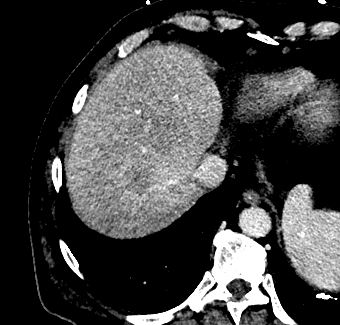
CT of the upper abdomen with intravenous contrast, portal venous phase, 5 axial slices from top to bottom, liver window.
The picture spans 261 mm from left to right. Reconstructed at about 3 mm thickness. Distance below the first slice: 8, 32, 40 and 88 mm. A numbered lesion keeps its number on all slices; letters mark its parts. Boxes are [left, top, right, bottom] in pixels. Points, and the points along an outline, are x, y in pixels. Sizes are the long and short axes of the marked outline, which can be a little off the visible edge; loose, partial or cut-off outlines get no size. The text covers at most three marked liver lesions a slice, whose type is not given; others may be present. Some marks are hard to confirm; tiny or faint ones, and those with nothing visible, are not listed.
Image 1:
(1) This slice shows a round hypoattenuating lesion in the right hepatic lobe, about 2.0 x 1.8 cm. Its attenuation is about 80 HU; the adjacent liver is about 105 HU. It lies within [129, 168, 149, 190].
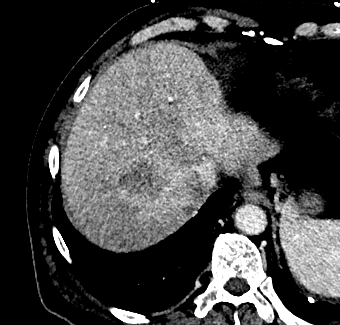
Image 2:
This slice shows four marked liver lesions. (1) 3.4 x 2.7 cm hypoattenuating mass lesion in the right lobe, within [119, 161, 163, 197]. (2) 1.9 x 1.3 cm oval hypoattenuating focal lesion in the liver, within [187, 179, 205, 201]. (3) Hypoattenuating focal lesion, in the liver, at (175, 142). It is larger on the slices below. Lesion 1's attenuation is about 70 HU; the adjacent liver is about 100 HU.
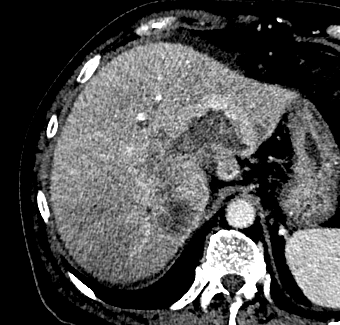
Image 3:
Two marked liver lesions are seen on this slice. (3) Large hypoattenuating mass lesion, in the liver, at (209, 143). (4) Hypoattenuating lesion, 1.2 x 1.0 cm, in the left hepatic lobe, within [254, 123, 267, 137]. Lesion 3 is hypoattenuating to the liver parenchyma by about 40 HU (60 versus 100 HU). It is partially enhancing, ranging from about 30 to 95 HU.
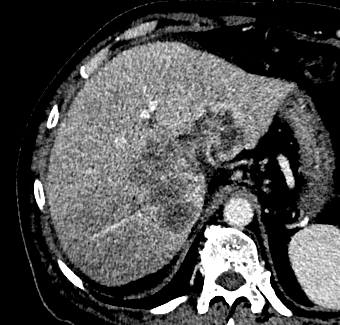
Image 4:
(3) Hypoattenuating mass in the liver, about 10.2 x 6.0 cm overall. Its attenuation is about 60 HU; the adjacent liver is about 95 HU. It enhances only in part, measuring from about 25 to 95 HU. Its edge follows 207,111 230,112 243,127 247,141 211,174 189,177 185,198 195,206 196,213 182,231 173,232 161,225 158,208 149,201 147,192 130,180 130,168 149,140 176,133.
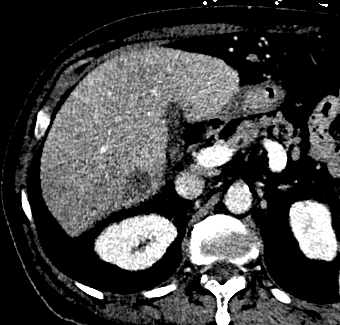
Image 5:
(3) A poorly enhancing, hypoattenuating mass lesion is seen mostly in the right hepatic lobe. This slice passes near its lower end. It is hypoattenuating to the liver parenchyma by about 40 HU (45 versus 85 HU). Location on the image: (140, 183).
IMPRESSION: Five marked liver lesions are seen on these slices in both lobes.